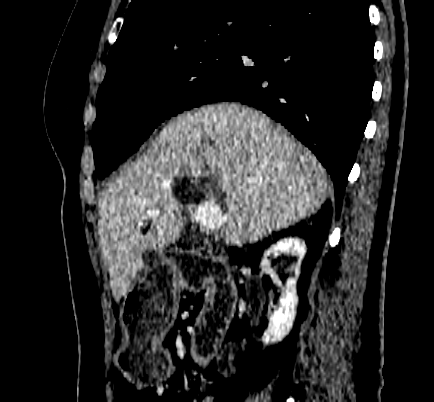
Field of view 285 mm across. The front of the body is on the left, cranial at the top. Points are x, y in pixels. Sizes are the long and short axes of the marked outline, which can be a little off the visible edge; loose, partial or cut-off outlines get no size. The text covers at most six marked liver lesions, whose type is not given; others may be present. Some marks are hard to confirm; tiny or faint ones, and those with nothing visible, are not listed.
Liver CT with intravenous contrast, portal venous phase, sagittal reformat, liver window.
This plane shows two marked liver lesions. (1) Lobulated hypoattenuating mass lesion in the liver, at (190, 191). (2) 12 x 11 mm hypoattenuating lesion in the liver, at (150, 257). Lesion 1 measures about 30 HU against about 105 HU in the liver around it. It enhances only in part, measuring from about -5 to 75 HU. Its outline is notched, as when neighboring lesions touch. It is well defined.